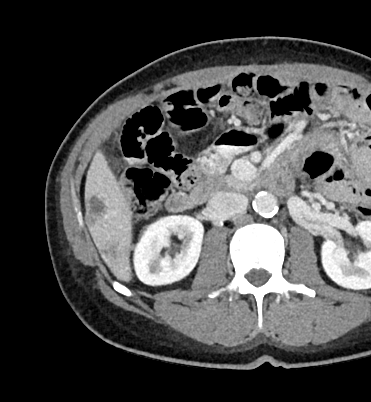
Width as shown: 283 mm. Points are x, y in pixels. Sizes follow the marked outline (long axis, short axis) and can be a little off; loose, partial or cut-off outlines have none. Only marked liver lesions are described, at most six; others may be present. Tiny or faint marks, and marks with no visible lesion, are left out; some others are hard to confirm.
CT abdomen with intravenous contrast, portal venous phase, axial image, abdominal window (level 50, width 350 HU).
FINDINGS: Two marked liver lesions are seen on this slice. (1) 18 x 15 mm hypoattenuating, poorly enhancing focal lesion in the right hepatic lobe, at (96, 207). (2) Hypoattenuating lesion in the right hepatic lobe, at (113, 249). Lesion 1 measures about 45 HU against about 125 HU in the liver around it.
Impression: Multiple liver lesions in the right lobe, up to 1.8 cm here.